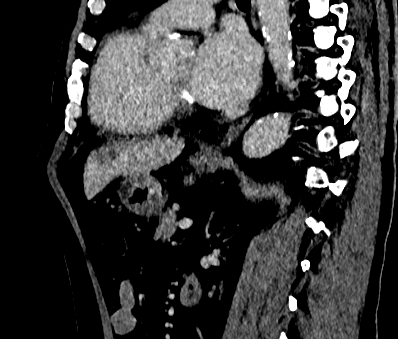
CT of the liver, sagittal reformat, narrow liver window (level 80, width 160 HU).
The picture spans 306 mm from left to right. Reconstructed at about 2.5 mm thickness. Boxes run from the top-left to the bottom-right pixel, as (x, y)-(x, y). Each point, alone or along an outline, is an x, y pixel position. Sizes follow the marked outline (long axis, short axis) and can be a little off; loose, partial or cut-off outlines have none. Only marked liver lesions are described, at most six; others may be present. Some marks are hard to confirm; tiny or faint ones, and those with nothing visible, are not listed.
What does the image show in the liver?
A hypoattenuating focal lesion is seen in the left hepatic lobe; it measures about 18 x 13 mm on this plane.
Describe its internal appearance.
Its attenuation is about 60 HU; the adjacent liver is about 85 HU.
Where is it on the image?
Location on the image: (96, 144)-(116, 163).